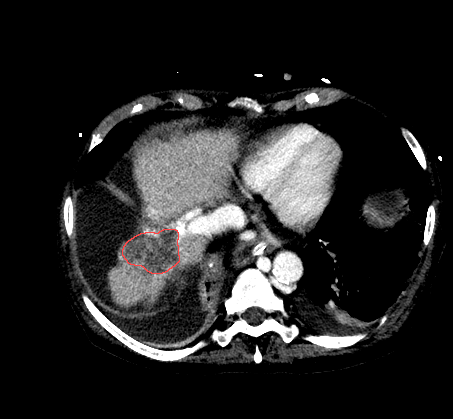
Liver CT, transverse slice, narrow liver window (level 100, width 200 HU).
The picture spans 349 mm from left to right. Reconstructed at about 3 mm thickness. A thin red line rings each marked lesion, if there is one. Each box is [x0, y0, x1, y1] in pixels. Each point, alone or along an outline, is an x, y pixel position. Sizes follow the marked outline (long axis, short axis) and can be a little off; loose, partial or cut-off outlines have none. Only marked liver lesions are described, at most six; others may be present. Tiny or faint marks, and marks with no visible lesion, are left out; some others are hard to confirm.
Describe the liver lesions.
An ovoid hypoattenuating mass lesion is seen in the right hepatic lobe; it measures about 4.5 x 3.2 cm on this slice.
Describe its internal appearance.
It measures about 75 HU against about 110 HU in the liver around it.